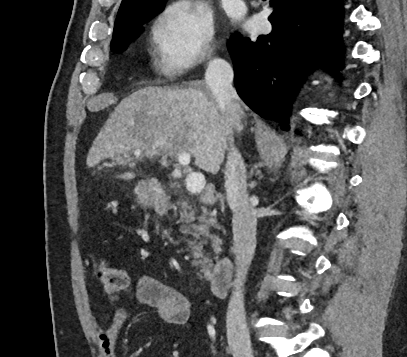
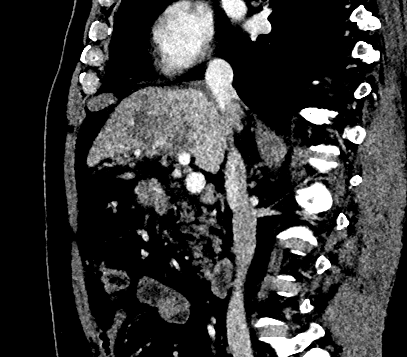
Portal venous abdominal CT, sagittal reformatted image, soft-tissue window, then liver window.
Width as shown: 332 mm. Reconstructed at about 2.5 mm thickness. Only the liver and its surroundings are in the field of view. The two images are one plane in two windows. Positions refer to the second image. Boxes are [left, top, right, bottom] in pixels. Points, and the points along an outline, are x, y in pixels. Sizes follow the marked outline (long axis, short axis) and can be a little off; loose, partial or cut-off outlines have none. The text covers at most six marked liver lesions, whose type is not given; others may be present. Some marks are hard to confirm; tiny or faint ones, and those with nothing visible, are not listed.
On this image: A large slightly hypoattenuating mass is seen in the left lobe. Its attenuation is about 65 HU; the adjacent liver is about 80 HU. It lies at (148, 126).
Conclusion: Large slightly hypoattenuating mass in the left lobe.